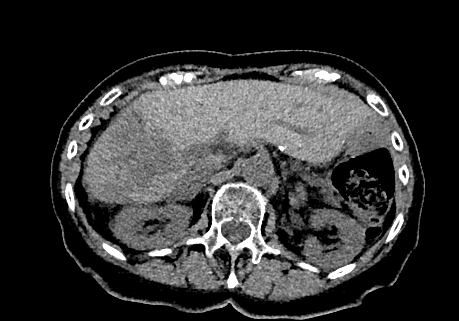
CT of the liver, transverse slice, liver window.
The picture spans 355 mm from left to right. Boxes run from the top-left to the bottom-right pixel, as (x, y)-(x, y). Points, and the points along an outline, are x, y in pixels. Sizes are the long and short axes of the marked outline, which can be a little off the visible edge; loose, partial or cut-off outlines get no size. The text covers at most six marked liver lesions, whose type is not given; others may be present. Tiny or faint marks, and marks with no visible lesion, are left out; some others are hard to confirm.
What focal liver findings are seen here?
A large mass lesion is seen mostly in the right hepatic lobe.
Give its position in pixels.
It lies at (150, 160).